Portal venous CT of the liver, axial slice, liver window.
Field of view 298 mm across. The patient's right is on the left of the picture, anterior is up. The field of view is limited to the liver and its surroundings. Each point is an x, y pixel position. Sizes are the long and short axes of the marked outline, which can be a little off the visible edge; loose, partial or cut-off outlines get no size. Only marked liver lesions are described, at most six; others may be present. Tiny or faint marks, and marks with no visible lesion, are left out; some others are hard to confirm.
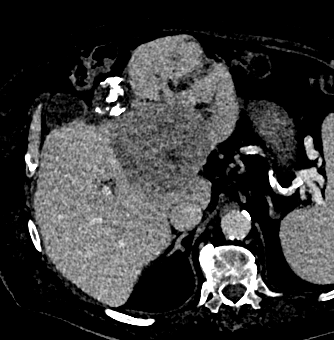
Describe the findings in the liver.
A large hypoattenuating lesion is seen in the liver.
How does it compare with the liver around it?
It measures about 75 HU against about 100 HU in the liver around it. Its attenuation is heterogeneous, from about 40 to 105 HU. It contains markedly hyperattenuating material (over 1000 HU).
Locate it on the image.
It lies at (161, 146).